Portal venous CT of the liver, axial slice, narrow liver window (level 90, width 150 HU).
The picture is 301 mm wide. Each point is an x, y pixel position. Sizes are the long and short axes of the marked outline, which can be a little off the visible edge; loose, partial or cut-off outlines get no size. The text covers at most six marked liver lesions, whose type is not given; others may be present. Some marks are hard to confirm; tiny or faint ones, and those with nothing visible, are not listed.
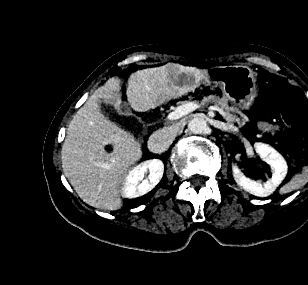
FINDINGS: Two focal liver lesions are marked on this slice. (1) Hypoattenuating focal lesion, mostly in the left hepatic lobe, at (183, 80). It is larger on the slices above. (2) Hypoattenuating lesion, 9 mm, in the right lobe, at (108, 148). Lesion 1's attenuation is about 80 HU; the adjacent liver is about 110 HU.
IMPRESSION: Multiple liver lesions in both lobes.